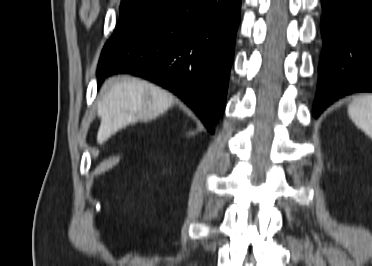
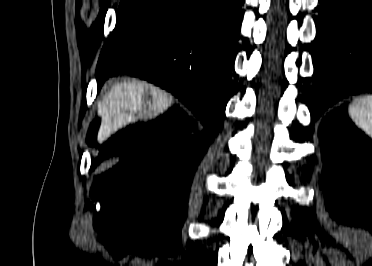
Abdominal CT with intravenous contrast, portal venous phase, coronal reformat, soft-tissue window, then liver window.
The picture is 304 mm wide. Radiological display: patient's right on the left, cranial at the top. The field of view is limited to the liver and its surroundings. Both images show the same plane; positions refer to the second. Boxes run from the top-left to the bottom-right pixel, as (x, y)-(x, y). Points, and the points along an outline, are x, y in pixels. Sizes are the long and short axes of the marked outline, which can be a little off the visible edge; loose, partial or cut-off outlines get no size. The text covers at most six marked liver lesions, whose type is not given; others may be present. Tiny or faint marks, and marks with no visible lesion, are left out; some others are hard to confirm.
On this image: Hypoattenuating lesion in the right hepatic lobe. It lies at (147, 96).
IMPRESSION: Hypoattenuating lesion in the right hepatic lobe.